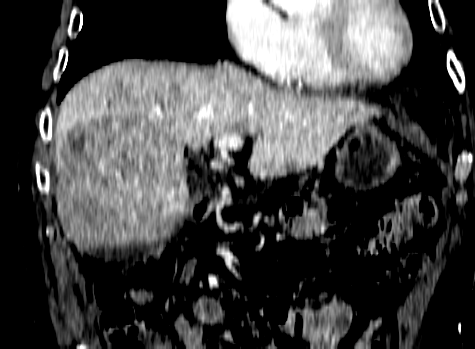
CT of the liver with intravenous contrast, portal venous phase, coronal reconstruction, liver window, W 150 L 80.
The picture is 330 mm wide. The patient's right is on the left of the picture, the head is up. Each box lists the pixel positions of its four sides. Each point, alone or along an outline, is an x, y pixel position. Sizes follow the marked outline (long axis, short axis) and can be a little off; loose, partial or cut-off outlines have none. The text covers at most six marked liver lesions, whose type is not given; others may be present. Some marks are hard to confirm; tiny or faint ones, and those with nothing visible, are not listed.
At least three marked liver lesions are seen on this plane. (1) Large hypoattenuating mass lesion, mostly in the right hepatic lobe, at (118, 198). (2) 12 by 9 mm hypoattenuating focal lesion in the liver, outline (175, 83) (177, 86) (181, 86) (180, 96) (177, 97) (177, 100) (173, 100) (173, 97) (170, 96) (169, 92) (169, 86) (174, 86). (3) Hypoattenuating lesion, in the left hepatic lobe, at (291, 163). Lesion 1's attenuation is about 85 HU; the adjacent liver is about 105 HU. It shows heterogeneous contrast enhancement, from about 55 to 110 HU.